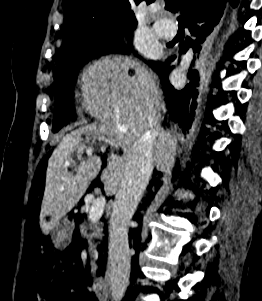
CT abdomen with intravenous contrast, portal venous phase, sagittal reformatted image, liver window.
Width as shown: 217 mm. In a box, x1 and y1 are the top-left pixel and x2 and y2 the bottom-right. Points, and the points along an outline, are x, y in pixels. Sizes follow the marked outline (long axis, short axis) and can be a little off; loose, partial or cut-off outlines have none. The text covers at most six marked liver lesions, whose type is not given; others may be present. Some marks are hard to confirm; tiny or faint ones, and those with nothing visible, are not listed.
Findings: Three focal liver lesions are marked on this plane. (1) Hypoattenuating lesion, in the liver, at (118, 151). (2) 7 mm hypoattenuating lesion in the liver, within x1=128 y1=69 x2=134 y2=75. (3) Hypoattenuating lesion, 7 mm, in the left liver lobe, within x1=44 y1=216 x2=51 y2=222. At this size, lesions 2 and 3 are too small to characterize.
IMPRESSION: Multiple liver lesions. All are hypoattenuating to the liver.